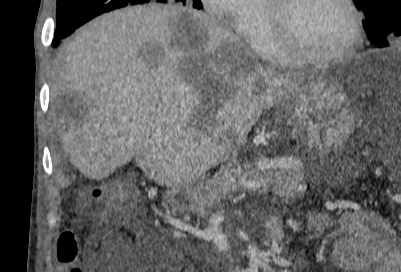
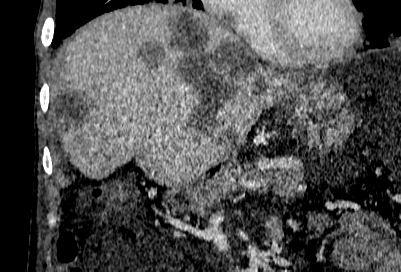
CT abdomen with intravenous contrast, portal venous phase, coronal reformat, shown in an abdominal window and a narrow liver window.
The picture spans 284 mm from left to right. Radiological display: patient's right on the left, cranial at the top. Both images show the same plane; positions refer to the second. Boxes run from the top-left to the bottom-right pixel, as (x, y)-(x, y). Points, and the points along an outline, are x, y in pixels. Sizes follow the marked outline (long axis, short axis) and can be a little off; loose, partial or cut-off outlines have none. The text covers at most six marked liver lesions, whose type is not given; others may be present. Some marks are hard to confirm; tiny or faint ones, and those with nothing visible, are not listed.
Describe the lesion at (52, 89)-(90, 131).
Rounded poorly enhancing, hypoattenuating mass in the right liver lobe, about 32 x 31 mm. Its attenuation is about 35 HU; the adjacent liver is about 75 HU.
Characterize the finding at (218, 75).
Large hypoattenuating, poorly enhancing mass in the liver. It is hypoattenuating to the liver parenchyma by about 45 HU (40 versus 85 HU). It may consist of adjoining lesions.